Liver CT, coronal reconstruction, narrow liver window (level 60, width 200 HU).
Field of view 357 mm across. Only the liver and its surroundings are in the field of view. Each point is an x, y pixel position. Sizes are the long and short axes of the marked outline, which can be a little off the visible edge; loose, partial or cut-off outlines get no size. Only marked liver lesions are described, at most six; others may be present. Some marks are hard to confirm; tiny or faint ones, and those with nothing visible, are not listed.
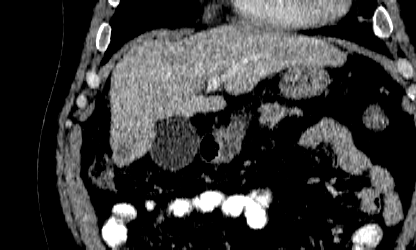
- Findings: There is a rounded hypoattenuating focal lesion in the right hepatic lobe, measuring about 14 by 12 mm.
- Appearance: It is hypoattenuating to the liver parenchyma by about 30 HU (40 versus 70 HU).
- Position: (122, 150).
- Impression: Rounded hypoattenuating focal lesion, 1.4 cm, in the right hepatic lobe.